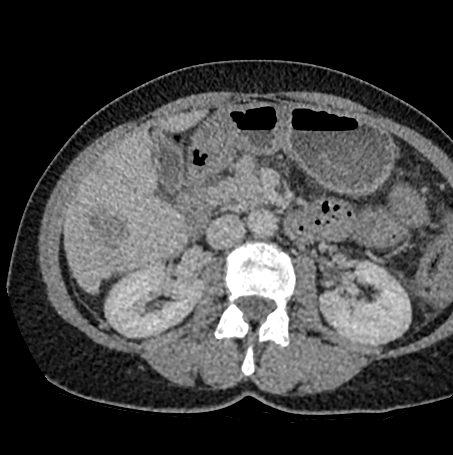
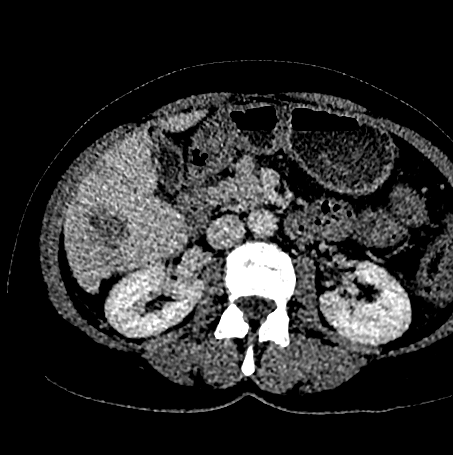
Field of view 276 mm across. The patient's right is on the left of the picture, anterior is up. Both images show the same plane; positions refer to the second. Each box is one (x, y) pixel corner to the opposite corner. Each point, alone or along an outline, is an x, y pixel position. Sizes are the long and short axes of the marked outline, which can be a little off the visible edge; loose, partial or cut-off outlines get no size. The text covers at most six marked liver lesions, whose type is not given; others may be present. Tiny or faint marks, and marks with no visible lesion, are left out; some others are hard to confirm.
CT abdomen with intravenous contrast, portal venous phase, axial slice, shown in an abdominal window and a narrow liver window.
A hypoattenuating lesion is seen in the right liver lobe. This slice passes near its lower end. Its attenuation is about 65 HU; the adjacent liver is about 90 HU. It enhances only in part, measuring from about 30 to 95 HU. Location on the image: (105, 231).